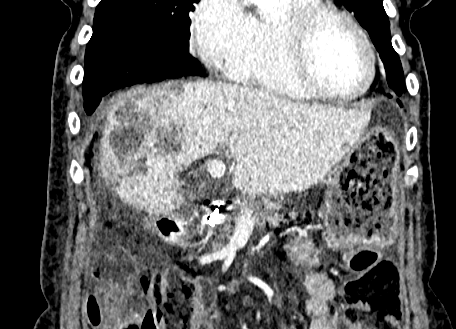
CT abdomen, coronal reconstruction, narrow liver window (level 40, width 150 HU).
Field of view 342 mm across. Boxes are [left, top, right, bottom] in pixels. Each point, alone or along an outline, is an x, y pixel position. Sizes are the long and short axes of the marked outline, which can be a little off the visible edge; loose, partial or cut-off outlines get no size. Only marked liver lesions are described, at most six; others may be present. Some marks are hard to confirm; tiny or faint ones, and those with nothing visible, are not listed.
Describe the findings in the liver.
Two marked liver lesions are seen on this plane. (1) Large hypoattenuating mass, mostly in the right hepatic lobe, at (139, 134). (2) Hypoattenuating lesion in the left lobe, at (221, 147).
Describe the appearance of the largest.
Lesion 1's attenuation is about 50 HU; the adjacent liver is about 75 HU. Its attenuation is heterogeneous, from about 25 to 80 HU. It may consist of adjoining lesions.